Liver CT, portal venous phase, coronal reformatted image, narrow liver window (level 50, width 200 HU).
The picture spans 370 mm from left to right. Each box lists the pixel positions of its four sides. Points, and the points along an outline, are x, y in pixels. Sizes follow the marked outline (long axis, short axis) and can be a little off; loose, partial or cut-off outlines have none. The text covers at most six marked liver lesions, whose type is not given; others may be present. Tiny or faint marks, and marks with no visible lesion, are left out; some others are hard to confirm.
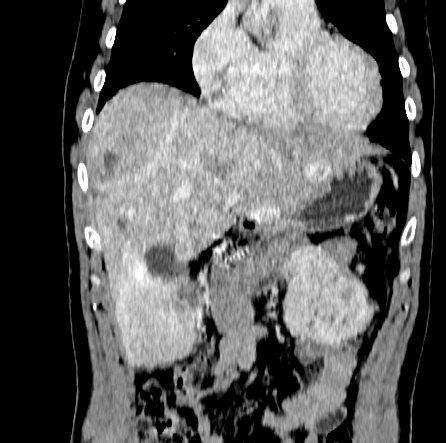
- Findings: At least five marked liver lesions are seen on this plane. (1) Large lesion with heterogeneous enhancement, mainly in the right lobe, at (132, 141). (2) Hypoattenuating lesion, in the liver, at (179, 300). Only its margin lies in this plane. (3) 21 x 14 mm oval hyperattenuating lesion in the left lobe, within left=305, top=164, right=329, bottom=180. (4) Hyperattenuating lesion in the left hepatic lobe, at (268, 212). (5) 11 x 8 mm hypoattenuating lesion in the right lobe, within left=117, top=219, right=126, bottom=230.
- Impression: Multiple liver lesions in both lobes.